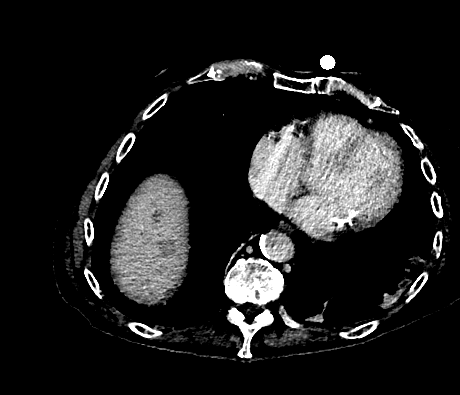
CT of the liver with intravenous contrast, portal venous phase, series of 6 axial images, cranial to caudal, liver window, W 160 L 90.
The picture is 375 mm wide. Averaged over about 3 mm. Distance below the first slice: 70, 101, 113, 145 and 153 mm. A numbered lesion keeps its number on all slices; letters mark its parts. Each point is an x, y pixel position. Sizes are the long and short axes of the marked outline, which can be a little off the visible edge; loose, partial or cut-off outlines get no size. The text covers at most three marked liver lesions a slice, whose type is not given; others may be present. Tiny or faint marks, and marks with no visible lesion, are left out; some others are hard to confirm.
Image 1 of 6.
Two focal liver lesions are marked on this slice. (1) 13 by 10 mm oval mildly hypoattenuating lesion in the right hepatic lobe, at (167, 249). (2) Hypoattenuating lesion, 7 mm, in the right lobe, at (156, 215). At this size, lesion 2 is too small to characterize. Lesion 1 is hypoattenuating to the liver parenchyma by about 15 HU (85 versus 100 HU).
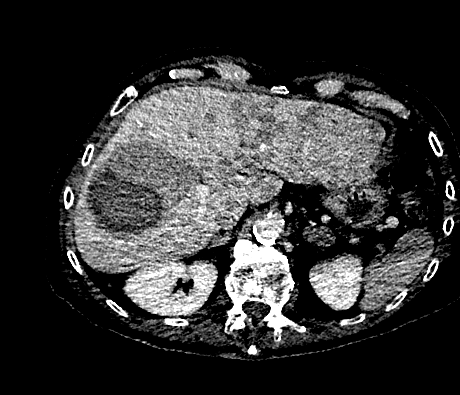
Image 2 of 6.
There are at least five marked areas on this slice; they are parts of at least four liver lesions. (3) 92 by 74 mm hypoattenuating lesion mostly in the right hepatic lobe, at (124, 196). (4a) Lobulated hypoattenuating part, in the left lobe, at (256, 125). (4b) 16 by 10 mm hypoattenuating part in the left hepatic lobe, at (312, 111). Lesion 3's attenuation is about 70 HU; the adjacent liver is about 110 HU.
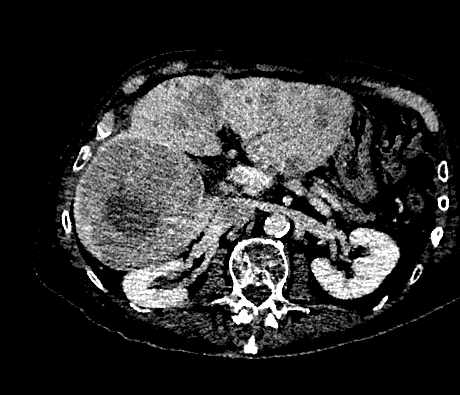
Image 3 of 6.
Four marked liver lesions are seen on this slice. (3) Large hypoattenuating mass mostly in the right hepatic lobe, at (144, 196). (5) Hypoattenuating lesion in the liver, at (206, 101). (6) 15 by 10 mm oval hypoattenuating focal lesion in the left liver lobe, at (321, 121). Lesion 3 measures about 85 HU against about 105 HU in the liver around it. It shows heterogeneous contrast enhancement, from about 40 to 115 HU.
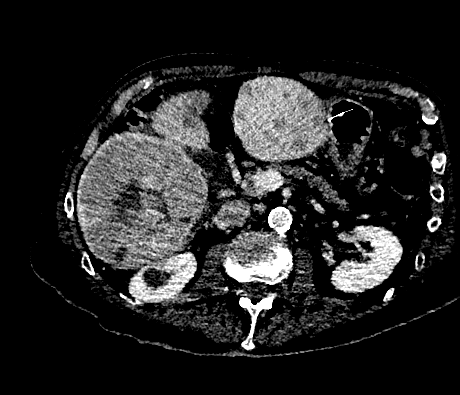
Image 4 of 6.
At least three marked liver lesions are seen on this slice. (3) 109 by 102 mm rounded hypoattenuating lesion mainly in the right lobe, at (141, 197). (5) Hypoattenuating lesion, 32 by 14 mm, in the liver, at (191, 113). (7) Hypoattenuating focal lesion, in the left hepatic lobe, at (278, 123). Lesion 3 measures about 85 HU against about 110 HU in the liver around it. It shows heterogeneous contrast enhancement, from about 40 to 115 HU.
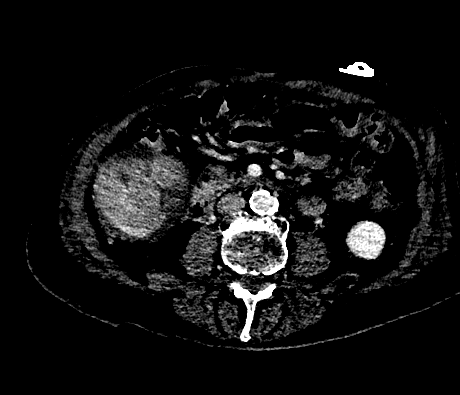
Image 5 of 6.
(3) There is a large mass in the right liver lobe. It is partially enhancing, ranging from about 25 to 105 HU. Position: (150, 194).
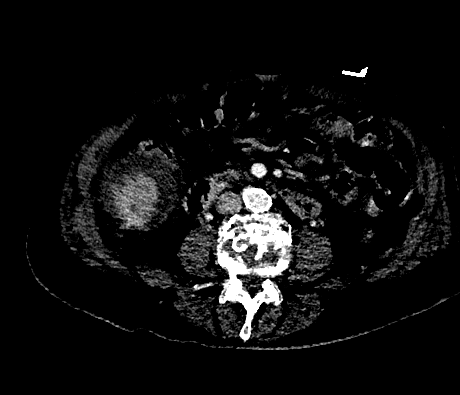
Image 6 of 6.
(3) Mass in the right hepatic lobe. It is larger on the slices above. It enhances only in part, measuring from about 10 to 95 HU. Location on the image: (139, 183).
IMPRESSION: The scan holds more than 15 marked liver lesions in both lobes.